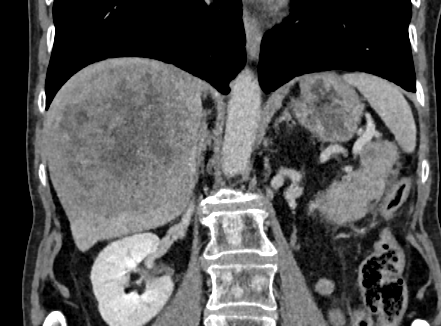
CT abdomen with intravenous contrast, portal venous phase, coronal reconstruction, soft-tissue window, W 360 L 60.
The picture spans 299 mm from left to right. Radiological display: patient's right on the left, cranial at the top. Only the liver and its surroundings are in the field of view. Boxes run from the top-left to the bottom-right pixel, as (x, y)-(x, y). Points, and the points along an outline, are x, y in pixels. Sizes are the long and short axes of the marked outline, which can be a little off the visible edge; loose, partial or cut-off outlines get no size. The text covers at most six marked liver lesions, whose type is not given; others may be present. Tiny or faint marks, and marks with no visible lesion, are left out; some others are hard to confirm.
Description: This plane shows a large hypoattenuating mass mostly in the right hepatic lobe. It is hypoattenuating to the liver parenchyma by about 30 HU (55 versus 85 HU). It is partially enhancing, ranging from about 20 to 80 HU. Location on the image: (124, 142).
Conclusion: Large hypoattenuating mass mostly in the right hepatic lobe.